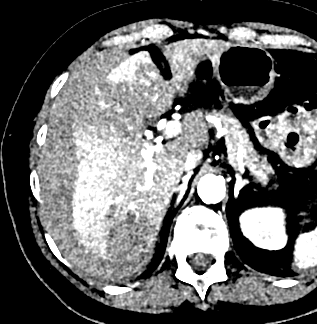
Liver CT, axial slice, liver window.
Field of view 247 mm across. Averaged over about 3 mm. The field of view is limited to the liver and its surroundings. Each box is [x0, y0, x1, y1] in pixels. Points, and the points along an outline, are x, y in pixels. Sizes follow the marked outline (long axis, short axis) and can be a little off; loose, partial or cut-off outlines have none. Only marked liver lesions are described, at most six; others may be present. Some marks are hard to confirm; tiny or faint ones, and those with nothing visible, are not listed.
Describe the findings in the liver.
A faintly hypoattenuating lesion is seen in the right hepatic lobe. This slice passes near its lower end.
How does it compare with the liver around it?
It measures about 65 HU against about 80 HU in the liver around it.
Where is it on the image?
Position: (128, 237).